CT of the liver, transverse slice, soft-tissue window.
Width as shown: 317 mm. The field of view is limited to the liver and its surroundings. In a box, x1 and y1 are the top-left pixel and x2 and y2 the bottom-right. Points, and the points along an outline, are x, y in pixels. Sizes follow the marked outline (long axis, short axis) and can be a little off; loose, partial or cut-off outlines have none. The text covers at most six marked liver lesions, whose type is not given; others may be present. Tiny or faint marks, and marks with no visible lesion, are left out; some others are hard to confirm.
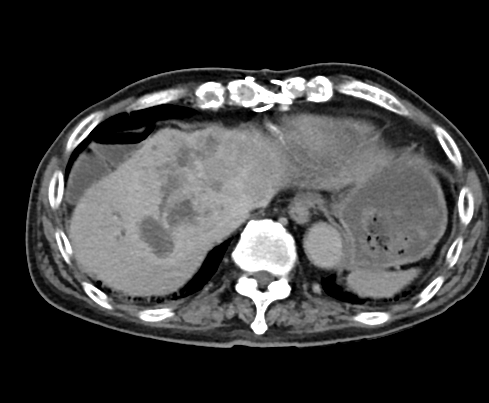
There is a large hypoattenuating lesion mostly in the right hepatic lobe. It measures about 80 HU against about 105 HU in the liver around it. Its attenuation is heterogeneous, from about 30 to 105 HU. Its outline is notched, as when neighboring lesions touch. Location on the image: (189, 172).